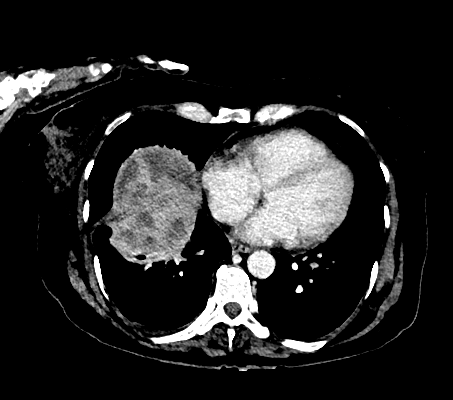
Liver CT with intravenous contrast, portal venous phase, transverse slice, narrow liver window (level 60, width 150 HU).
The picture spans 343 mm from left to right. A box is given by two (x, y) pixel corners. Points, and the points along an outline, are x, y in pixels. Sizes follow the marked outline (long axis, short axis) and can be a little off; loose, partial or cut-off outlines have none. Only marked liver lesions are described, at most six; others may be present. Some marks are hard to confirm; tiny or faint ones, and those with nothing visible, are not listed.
Findings: This slice shows five marked areas, which belong to three liver lesions. (1a) Large lobulated hypoattenuating part in the liver, subcapsular, at (160, 167). (1b) Mildly hypoattenuating part in the right hepatic lobe, at (132, 239). (1c) Ovoid poorly enhancing, hypoattenuating part, 21 by 13 mm, mainly in the right lobe, outline (175, 218) (180, 218) (185, 222) (185, 230) (178, 239) (168, 242) (166, 241) (164, 236) (170, 222). (2) 15 by 12 mm poorly enhancing, hypoattenuating focal lesion in the right lobe, outline (139, 211) (146, 211) (150, 214) (152, 218) (152, 225) (150, 227) (142, 227) (138, 224) (136, 220) (136, 215). (3) Hypoattenuating lesion in the right hepatic lobe, at (116, 218). Part 1a is hypoattenuating to the liver parenchyma by about 25 HU (45 versus 70 HU). It could be a cluster of lesions or two adjacent lesions that have merged.
Impression: Multiple liver lesions. All are hypoattenuating to the liver.